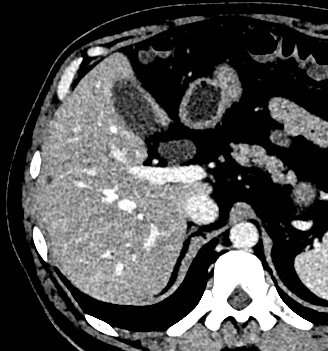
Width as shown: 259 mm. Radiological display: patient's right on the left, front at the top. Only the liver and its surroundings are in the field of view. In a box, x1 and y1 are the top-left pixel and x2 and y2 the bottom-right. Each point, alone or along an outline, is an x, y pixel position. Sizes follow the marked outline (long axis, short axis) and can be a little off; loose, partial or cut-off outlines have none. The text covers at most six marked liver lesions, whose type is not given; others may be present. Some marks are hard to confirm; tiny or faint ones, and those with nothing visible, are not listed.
CT abdomen, portal venous phase, transverse slice, liver window, W 180 L 60.
Hypoattenuating lesion in the right hepatic lobe, about 7 mm. It is too small to characterize. Its bounding box is x1=46 y1=176 x2=52 y2=183.